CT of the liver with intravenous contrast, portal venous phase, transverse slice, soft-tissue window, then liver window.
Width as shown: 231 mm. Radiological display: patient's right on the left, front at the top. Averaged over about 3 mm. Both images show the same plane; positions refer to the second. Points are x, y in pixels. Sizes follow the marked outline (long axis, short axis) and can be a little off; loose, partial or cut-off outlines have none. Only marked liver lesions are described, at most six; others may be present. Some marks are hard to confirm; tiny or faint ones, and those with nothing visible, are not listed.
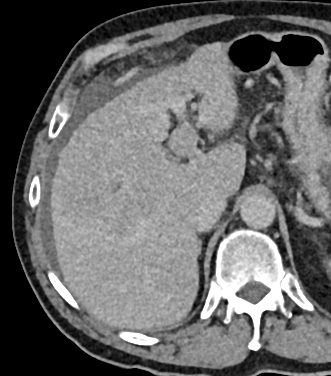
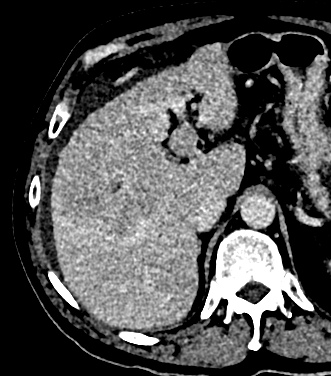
On this image: This slice shows a large mildly hypoattenuating lesion in the right hepatic lobe. It is larger on the slices above. Its attenuation is about 90 HU; the adjacent liver is about 105 HU. It may consist of adjoining lesions. Location on the image: (85, 200).
Conclusion: Large mildly hypoattenuating lesion in the right hepatic lobe.